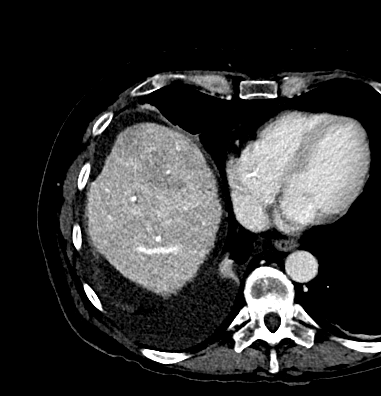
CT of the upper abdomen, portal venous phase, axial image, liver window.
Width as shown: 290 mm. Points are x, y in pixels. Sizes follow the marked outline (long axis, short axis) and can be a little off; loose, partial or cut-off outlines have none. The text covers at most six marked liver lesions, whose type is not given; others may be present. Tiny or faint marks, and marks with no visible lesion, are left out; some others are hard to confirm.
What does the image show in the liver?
There is a large lobulated heterogeneously enhancing lesion mainly in the right lobe.
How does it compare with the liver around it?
It could be a cluster of lesions or two adjacent lesions that have merged.
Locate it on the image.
Location on the image: (165, 167).